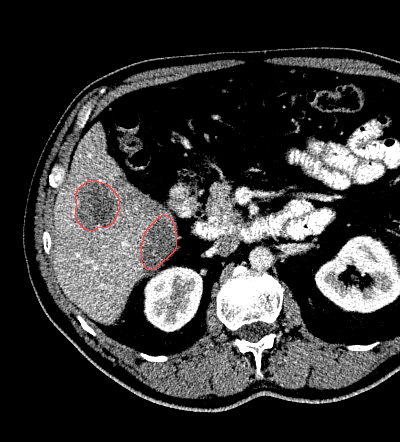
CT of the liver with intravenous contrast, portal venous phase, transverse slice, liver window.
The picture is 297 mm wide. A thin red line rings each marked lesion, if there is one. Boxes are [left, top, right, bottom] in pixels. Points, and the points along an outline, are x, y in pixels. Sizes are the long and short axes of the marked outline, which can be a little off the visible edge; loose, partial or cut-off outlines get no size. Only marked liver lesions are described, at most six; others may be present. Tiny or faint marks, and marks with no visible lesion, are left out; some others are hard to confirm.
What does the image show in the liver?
This slice shows two marked liver lesions. (1) 36 by 32 mm rounded hypoattenuating, poorly enhancing mass in the right liver lobe, at (97, 205). (2) 41 by 25 mm oval hypoattenuating, poorly enhancing lesion in the right lobe, subcapsular, at (159, 242).
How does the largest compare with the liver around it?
Lesion 1 measures about 45 HU against about 80 HU in the liver around it.